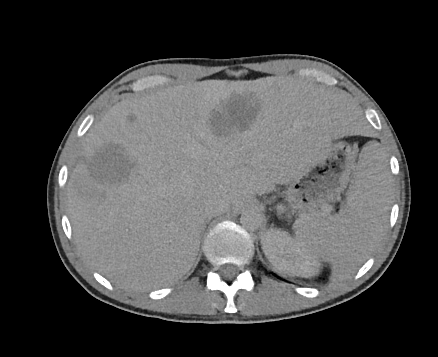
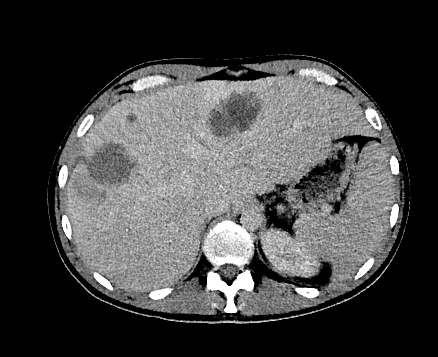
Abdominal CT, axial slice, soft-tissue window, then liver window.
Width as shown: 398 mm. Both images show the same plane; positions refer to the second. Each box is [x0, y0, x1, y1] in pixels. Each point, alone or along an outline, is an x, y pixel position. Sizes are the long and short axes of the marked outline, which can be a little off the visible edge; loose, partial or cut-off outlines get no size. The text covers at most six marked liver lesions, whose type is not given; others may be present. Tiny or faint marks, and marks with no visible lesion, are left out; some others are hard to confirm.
Description: This slice shows at least three marked liver lesions. (1) 5.3 x 3.5 cm hypoattenuating lesion in the left hepatic lobe, within [208, 92, 260, 136]. (2) Round hypoattenuating lesion, in the right liver lobe, at (110, 164). It is larger on the slices above. (3) 0.9 cm hypoattenuating focal lesion in the liver, within [127, 114, 135, 121]. At this size, lesion 3 is too small to characterize. Lesion 1's attenuation is about 40 HU; the adjacent liver is about 85 HU.
Conclusion: Multiple liver lesions in both lobes, up to 5.3 cm here. All are hypoattenuating to the liver.